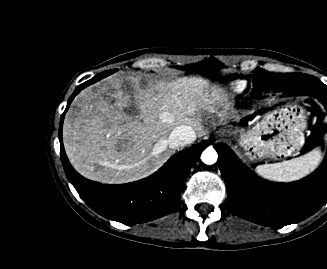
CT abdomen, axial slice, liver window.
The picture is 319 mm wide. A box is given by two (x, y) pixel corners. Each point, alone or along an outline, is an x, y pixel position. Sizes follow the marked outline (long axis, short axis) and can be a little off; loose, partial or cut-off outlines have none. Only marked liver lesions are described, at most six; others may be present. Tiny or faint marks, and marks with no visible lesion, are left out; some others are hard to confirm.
FINDINGS: There are at least three marked areas on this slice; they are parts of at least two liver lesions. (1a) Lobulated hypoattenuating part mainly in the right lobe, at (121, 99). (1b) Oval hypoattenuating part, 18 x 14 mm, in the right hepatic lobe, within (115, 136)-(131, 152). (2) 6 mm hypoattenuating lesion in the right hepatic lobe, toward the back, within (96, 165)-(101, 169). Lesion 2 is too small to characterize. Part 1a is hypoattenuating to the liver parenchyma by about 20 HU (80 versus 100 HU). Its outline is notched, as when neighboring lesions touch.
Impression: Multiple liver lesions in the right lobe. All are hypoattenuating to the liver.